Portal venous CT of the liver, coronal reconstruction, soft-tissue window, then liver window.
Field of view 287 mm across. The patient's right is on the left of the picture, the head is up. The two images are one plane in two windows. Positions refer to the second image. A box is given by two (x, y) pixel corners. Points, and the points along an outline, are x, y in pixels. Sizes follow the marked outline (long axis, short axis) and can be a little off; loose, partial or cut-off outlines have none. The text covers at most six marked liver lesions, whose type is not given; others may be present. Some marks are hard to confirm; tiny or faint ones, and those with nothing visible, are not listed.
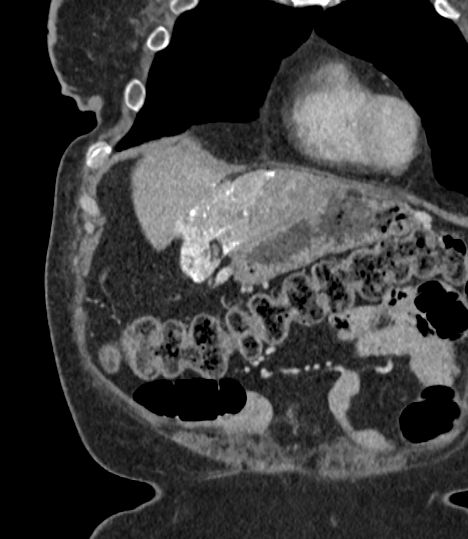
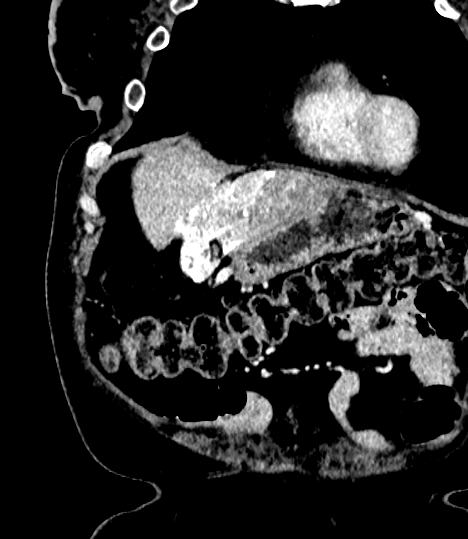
Findings: There is a hyperattenuating lesion in the liver. It measures about 160 HU against about 80 HU in the liver around it. Location on the image: (194, 257).
Impression: Hyperattenuating lesion in the liver on this plane.